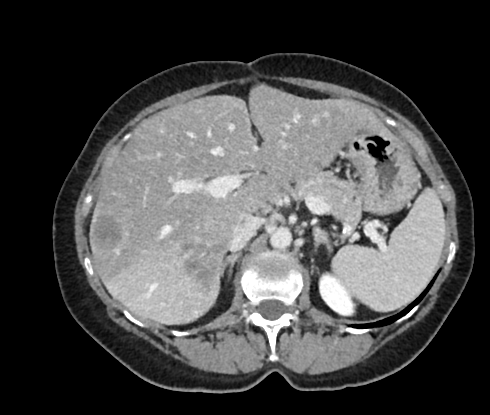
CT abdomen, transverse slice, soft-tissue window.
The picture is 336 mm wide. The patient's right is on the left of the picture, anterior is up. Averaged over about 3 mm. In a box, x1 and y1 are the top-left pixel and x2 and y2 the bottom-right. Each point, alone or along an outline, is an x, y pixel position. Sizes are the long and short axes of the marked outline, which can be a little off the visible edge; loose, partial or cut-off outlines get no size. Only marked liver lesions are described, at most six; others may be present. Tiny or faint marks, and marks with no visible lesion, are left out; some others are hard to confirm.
Description: This slice shows at least two marked liver lesions. (1) Hypoattenuating mass lesion, 42 by 29 mm, mostly in the right hepatic lobe, within x1=181 y1=232 x2=229 y2=291. (2) Hypoattenuating lesion, 26 by 21 mm, in the right lobe, subcapsular, within x1=92 y1=214 x2=121 y2=249. Lesion 1 measures about 85 HU against about 105 HU in the liver around it. It is heterogeneous, ranging from about 60 to 115 HU.
Summary: Multiple liver lesions in the right lobe, up to 4.2 cm here.